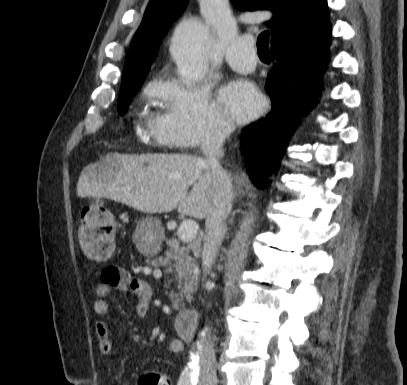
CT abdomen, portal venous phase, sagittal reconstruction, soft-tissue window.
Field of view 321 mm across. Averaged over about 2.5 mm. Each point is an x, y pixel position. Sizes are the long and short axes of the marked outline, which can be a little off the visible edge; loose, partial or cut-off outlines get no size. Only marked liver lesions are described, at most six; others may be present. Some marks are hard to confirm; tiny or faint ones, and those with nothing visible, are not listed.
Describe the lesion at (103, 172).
Ovoid hypoattenuating, poorly enhancing mass in the left liver lobe, about 31 x 22 mm. It is hypoattenuating to the liver parenchyma by about 35 HU (55 versus 90 HU).
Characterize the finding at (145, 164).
Hypoattenuating lesion in the left lobe, about 5 mm. It is too small to characterize.